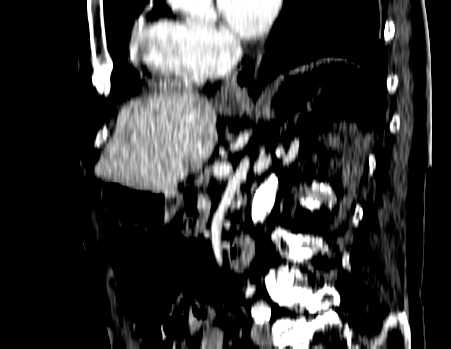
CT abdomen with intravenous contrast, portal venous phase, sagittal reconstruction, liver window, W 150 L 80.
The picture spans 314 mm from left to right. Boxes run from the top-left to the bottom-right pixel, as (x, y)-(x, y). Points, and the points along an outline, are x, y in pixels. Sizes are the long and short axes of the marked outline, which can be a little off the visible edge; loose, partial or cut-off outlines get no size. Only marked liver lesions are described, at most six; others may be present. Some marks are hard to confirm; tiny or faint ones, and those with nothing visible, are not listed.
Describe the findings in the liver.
This plane shows two marked liver lesions. (1) Hypoattenuating focal lesion in the left hepatic lobe, at (188, 163). (2) Hypoattenuating lesion, 7 x 5 mm, in the left liver lobe, within (123, 129)-(129, 139). At this size, lesion 2 is too small to characterize.
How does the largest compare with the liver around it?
Lesion 1's attenuation is about 80 HU; the adjacent liver is about 110 HU.